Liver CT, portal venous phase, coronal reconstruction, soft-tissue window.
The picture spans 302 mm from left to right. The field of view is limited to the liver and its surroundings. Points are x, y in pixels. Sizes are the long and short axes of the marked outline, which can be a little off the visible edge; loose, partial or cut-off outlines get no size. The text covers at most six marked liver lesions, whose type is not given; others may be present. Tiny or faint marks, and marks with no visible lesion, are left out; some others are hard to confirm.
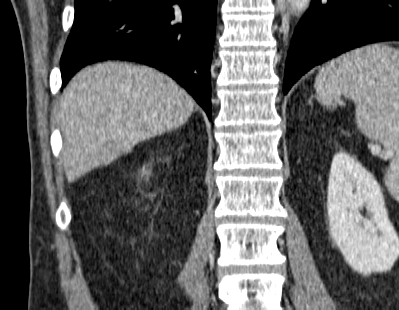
FINDINGS: An oval hypoattenuating lesion is seen in the right liver lobe, subcapsular; it measures about 24 by 15 mm on this plane. Its attenuation is about 75 HU; the adjacent liver is about 95 HU. It lies at (110, 149).
Impression: Oval hypoattenuating lesion in the right liver lobe, up to 2.4 cm here.